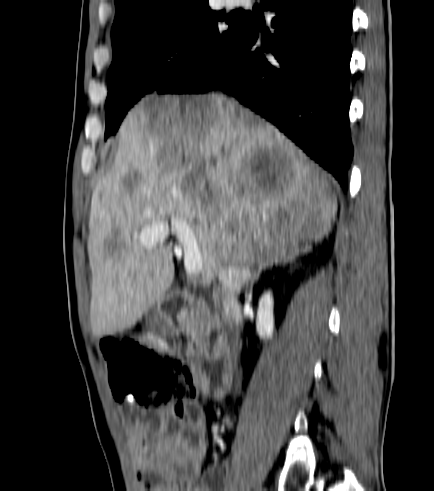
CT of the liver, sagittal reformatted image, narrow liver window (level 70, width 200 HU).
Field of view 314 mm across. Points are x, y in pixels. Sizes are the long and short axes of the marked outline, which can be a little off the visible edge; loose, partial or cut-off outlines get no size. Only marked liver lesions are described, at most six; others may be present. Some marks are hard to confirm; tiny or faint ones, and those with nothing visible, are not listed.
On this image: This plane shows at least six marked areas, which belong to at least three liver lesions. (1a) Large hypoattenuating part, in the liver, at (179, 128). (1b) Mildly hypoattenuating part mostly in the right hepatic lobe, at (291, 227). (2) Lesion in the left hepatic lobe, at (113, 246). This plane passes near its edge. (3) 2.1 x 1.4 cm lesion mostly in the left hepatic lobe, at (131, 181). (1c) Part, in the liver, subcapsular, at (228, 115). (1d) Hypoattenuating part in the liver, at (234, 223). Part 1a measures about 65 HU against about 85 HU in the liver around it. Its outline is notched, as when neighboring lesions touch.
Summary: Multiple liver lesions in both lobes.